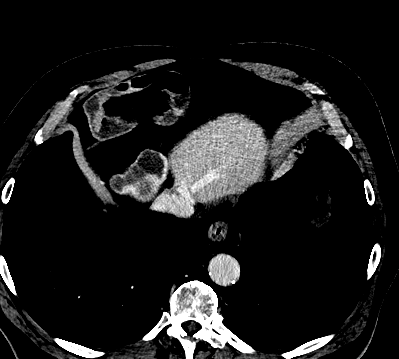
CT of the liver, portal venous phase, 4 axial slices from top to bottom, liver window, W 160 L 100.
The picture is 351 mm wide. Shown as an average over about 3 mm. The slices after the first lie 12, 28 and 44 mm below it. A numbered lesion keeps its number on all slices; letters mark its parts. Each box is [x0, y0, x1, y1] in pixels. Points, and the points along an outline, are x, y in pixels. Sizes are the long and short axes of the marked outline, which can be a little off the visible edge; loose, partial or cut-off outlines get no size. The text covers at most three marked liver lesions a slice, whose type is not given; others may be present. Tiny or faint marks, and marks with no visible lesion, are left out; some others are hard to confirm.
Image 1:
(1) A lobulated hypoattenuating lesion is seen in the liver, subcapsular; it measures about 5.0 x 2.8 cm overall on this slice. Its attenuation is about 50 HU; the adjacent liver is about 125 HU. It is partially enhancing, ranging from about 25 to 95 HU. Its edge follows 145,152 151,152 158,155 163,163 162,172 160,175 150,175 147,178 150,182 150,191 146,194 141,194 134,186 128,186 120,190 114,188 112,185 113,179 118,176 124,176.
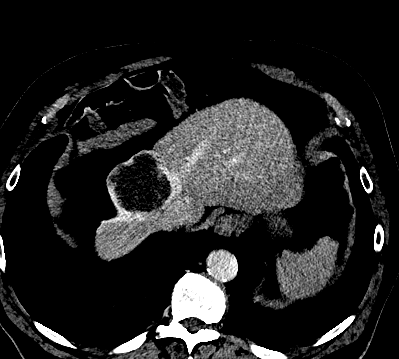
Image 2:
(1) Round hypoattenuating focal lesion in the liver, abutting the liver capsule, about 5.6 x 5.1 cm. Its attenuation is about 20 HU; the adjacent liver is about 110 HU. It is well circumscribed. It lies within [108, 154, 170, 211].
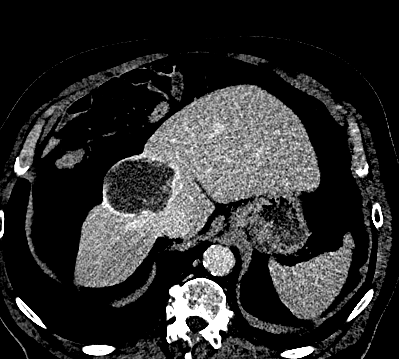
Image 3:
(1) A poorly enhancing, hypoattenuating mass lesion is seen in the liver, abutting the liver capsule; it measures about 6.4 x 5.0 cm on this slice. Its attenuation is about 45 HU; the adjacent liver is about 125 HU. It is well circumscribed. It lies within [105, 159, 173, 212].
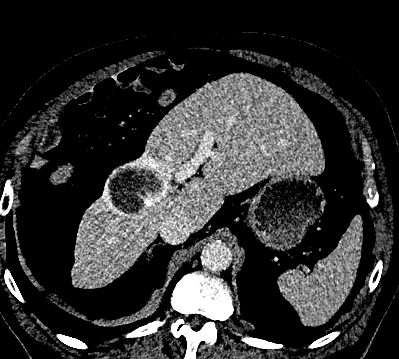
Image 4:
(1) Round poorly enhancing, hypoattenuating mass lesion in the liver, about 4.7 x 4.0 cm. Its attenuation is about 50 HU; the adjacent liver is about 125 HU. It is well defined. It lies within [108, 168, 160, 212].
IMPRESSION: One liver lesion is marked in the scan in both lobes. It spans 62 mm transverse, 55 mm anteroposterior and 61 mm craniocaudal, volume about 96 mL.